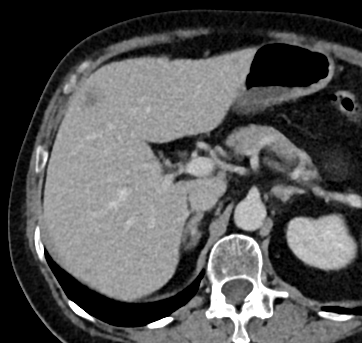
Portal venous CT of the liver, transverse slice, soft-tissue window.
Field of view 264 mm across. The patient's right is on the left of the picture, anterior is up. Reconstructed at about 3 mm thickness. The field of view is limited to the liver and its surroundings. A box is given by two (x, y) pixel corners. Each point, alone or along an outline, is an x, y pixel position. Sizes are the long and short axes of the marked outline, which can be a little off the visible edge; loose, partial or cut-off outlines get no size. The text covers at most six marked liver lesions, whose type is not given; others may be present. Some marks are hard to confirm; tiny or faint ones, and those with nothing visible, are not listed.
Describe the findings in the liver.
Two focal liver lesions are marked on this slice. (1) Hypoattenuating lesion, 19 x 15 mm, in the right liver lobe, anteriorly, outline (92, 85) (95, 85) (102, 90) (104, 98) (100, 103) (96, 105) (89, 107) (83, 106) (81, 101) (83, 93) (87, 87). (2) Hypoattenuating lesion in the right lobe, posteriorly, at (87, 271).
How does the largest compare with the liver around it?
Lesion 1 measures about 70 HU against about 100 HU in the liver around it.